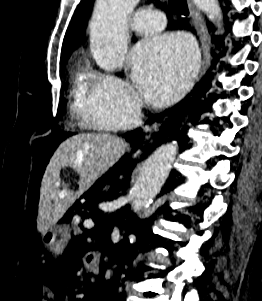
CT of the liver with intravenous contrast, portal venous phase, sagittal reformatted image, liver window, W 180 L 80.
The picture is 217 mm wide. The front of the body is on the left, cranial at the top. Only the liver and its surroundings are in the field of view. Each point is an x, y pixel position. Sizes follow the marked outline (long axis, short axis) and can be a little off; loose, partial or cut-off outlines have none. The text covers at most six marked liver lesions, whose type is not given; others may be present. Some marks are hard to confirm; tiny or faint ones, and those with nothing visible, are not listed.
This plane shows an ovoid hypoattenuating lesion in the left liver lobe, about 2.4 x 1.6 cm. It measures about 10 HU against about 95 HU in the liver around it. It is well circumscribed.